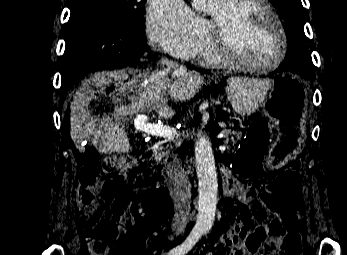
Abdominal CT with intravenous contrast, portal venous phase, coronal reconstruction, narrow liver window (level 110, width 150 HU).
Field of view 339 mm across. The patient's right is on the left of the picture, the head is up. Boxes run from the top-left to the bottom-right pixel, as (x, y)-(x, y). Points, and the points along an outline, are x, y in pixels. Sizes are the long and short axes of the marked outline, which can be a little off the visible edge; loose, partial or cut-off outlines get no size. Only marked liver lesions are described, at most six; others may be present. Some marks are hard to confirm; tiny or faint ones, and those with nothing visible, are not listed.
Hypoattenuating, poorly enhancing lesion in the right lobe. It is hypoattenuating to the liver parenchyma by about 50 HU (50 versus 100 HU). Location on the image: (103, 105).